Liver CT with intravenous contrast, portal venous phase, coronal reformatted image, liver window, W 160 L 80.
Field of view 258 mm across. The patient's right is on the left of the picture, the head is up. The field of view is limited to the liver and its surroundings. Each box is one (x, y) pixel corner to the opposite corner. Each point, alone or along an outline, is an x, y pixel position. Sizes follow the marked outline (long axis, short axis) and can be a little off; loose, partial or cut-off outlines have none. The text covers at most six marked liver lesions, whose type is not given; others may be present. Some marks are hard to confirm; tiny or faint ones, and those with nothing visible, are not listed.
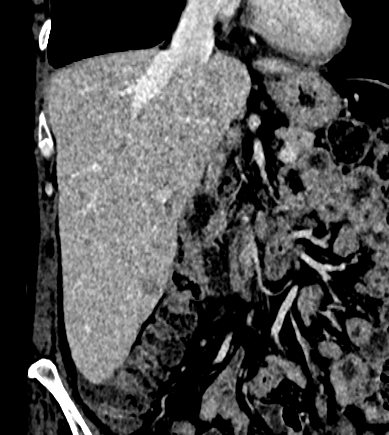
{"findings": "There is a round hypoattenuating focal lesion in the right hepatic lobe, measuring about 1.3 x 1.1 cm.", "appearance": "It measures about 70 HU against about 95 HU in the liver around it.", "position": "(142, 279) to (160, 294).", "impression": "Round hypoattenuating focal lesion in the right hepatic lobe, up to 1.3 cm here."}